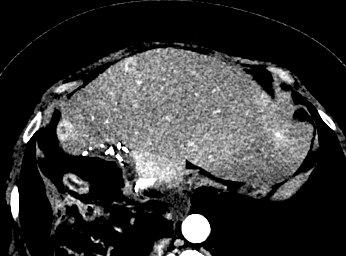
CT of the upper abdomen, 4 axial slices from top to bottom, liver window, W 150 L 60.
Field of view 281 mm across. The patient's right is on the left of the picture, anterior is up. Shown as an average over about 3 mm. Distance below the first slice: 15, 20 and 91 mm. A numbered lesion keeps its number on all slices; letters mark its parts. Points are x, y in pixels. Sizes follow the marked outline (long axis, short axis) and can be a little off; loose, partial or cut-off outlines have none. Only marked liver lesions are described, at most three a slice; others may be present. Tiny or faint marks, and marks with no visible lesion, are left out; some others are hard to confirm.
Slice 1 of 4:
Two marked liver lesions are seen on this slice. (1) Round hyperattenuating focal lesion, 1.7 x 1.5 cm, in the liver, at (64, 130). (2) 1.0 x 0.9 cm faintly hyperattenuating focal lesion in the liver, at (130, 65). Lesion 1 is hyperattenuating to the liver parenchyma by about 30 HU (95 versus 65 HU).
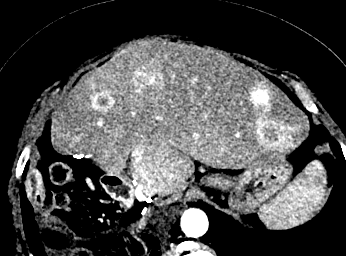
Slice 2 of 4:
Four marked liver lesions are seen on this slice. (3) 2.3 x 1.9 cm round faintly hyperattenuating lesion in the liver, at (268, 134). (4) Round hyperattenuating focal lesion, 1.7 x 1.6 cm, in the liver, at (101, 102). (5) Hyperattenuating lesion in the liver, at (140, 78). Lesion 3's attenuation is about 90 HU; the adjacent liver is about 75 HU.
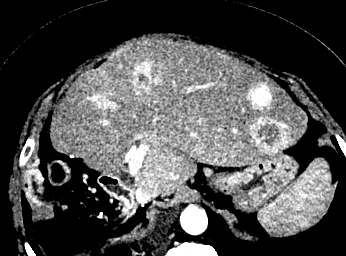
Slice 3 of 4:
Three focal liver lesions are marked on this slice. (3) Heterogeneous focal lesion, 2.7 x 2.2 cm, in the liver, at (267, 136). (6) 1.8 x 1.6 cm round hyperattenuating lesion in the liver, at (259, 98). (5) Slightly hypoattenuating focal lesion, in the liver, at (143, 77). Lesion 3's attenuation is heterogeneous, from about 45 to 115 HU.
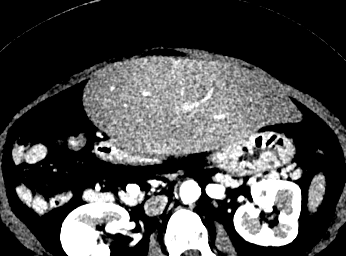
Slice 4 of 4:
No liver lesion is outlined on this slice.
Impression: Six liver lesions are marked in the scan.